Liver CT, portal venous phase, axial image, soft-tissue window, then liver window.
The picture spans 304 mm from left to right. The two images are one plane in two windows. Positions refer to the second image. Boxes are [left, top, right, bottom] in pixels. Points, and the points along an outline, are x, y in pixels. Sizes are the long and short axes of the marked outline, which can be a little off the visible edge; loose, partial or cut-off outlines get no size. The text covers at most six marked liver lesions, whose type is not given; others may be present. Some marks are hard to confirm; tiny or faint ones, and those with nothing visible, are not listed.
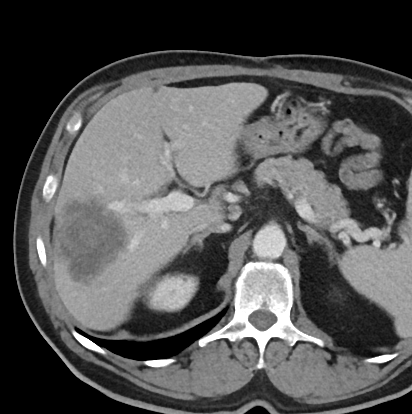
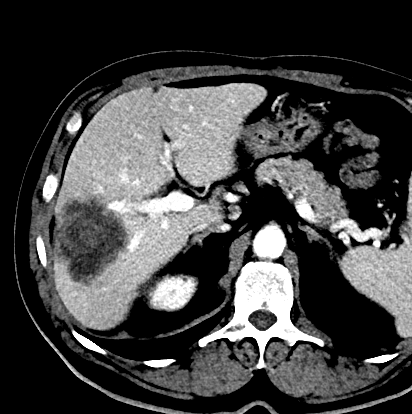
FINDINGS: This slice shows two marked liver lesions. (1) 64 x 56 mm hypoattenuating, poorly enhancing mass in the right liver lobe, within [54, 197, 128, 283]. (2) 4 mm hypoattenuating lesion in the liver, within [153, 88, 157, 91]. At this size, lesion 2 is too small to characterize. Lesion 1 is hypoattenuating to the liver parenchyma by about 65 HU (35 versus 100 HU).
Conclusion: Multiple liver lesions, up to 6.4 cm here.